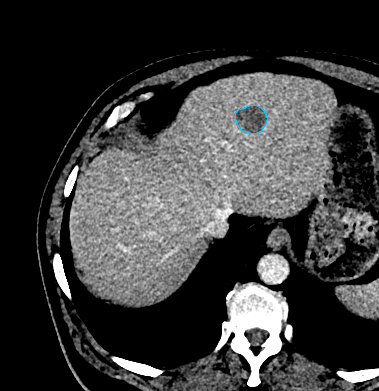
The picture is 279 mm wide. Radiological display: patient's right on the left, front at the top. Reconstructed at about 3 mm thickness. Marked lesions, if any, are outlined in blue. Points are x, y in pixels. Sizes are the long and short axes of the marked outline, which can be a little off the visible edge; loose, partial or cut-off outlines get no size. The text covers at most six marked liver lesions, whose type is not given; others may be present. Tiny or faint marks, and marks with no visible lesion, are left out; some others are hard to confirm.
Abdominal CT with intravenous contrast, portal venous phase, transverse slice, liver window.
This slice shows a round poorly enhancing, hypoattenuating lesion in the left lobe, about 2.3 x 2.0 cm. It is hypoattenuating to the liver parenchyma by about 40 HU (45 versus 85 HU).